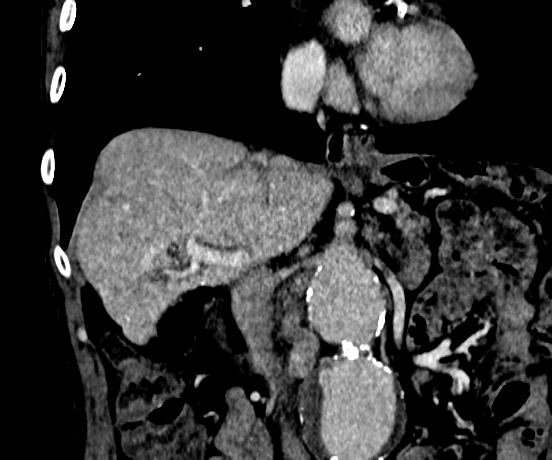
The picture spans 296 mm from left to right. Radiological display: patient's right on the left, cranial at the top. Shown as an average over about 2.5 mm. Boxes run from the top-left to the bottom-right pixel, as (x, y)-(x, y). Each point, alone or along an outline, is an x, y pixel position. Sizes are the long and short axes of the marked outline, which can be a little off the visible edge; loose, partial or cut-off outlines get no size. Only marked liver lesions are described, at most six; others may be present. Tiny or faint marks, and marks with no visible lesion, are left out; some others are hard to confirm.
CT abdomen, coronal reformatted image, liver window.
On this image: This plane shows a hypoattenuating lesion in the right lobe. Location on the image: (173, 251).
Conclusion: Hypoattenuating lesion in the right lobe.